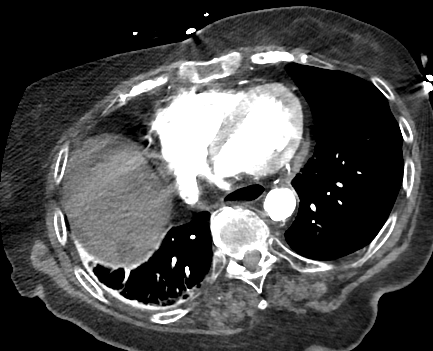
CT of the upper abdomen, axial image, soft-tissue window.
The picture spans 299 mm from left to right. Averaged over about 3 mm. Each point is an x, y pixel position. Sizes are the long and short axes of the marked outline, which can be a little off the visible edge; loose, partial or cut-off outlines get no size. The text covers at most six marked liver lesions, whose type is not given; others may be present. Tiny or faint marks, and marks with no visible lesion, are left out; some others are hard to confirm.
Findings: This slice shows a round hypoattenuating focal lesion in the right lobe, toward the back, about 15 x 12 mm. It is hypoattenuating to the liver parenchyma by about 25 HU (25 versus 50 HU). Position: (125, 250).
Impression: Round hypoattenuating focal lesion in the right lobe, 1.5 cm on this slice.